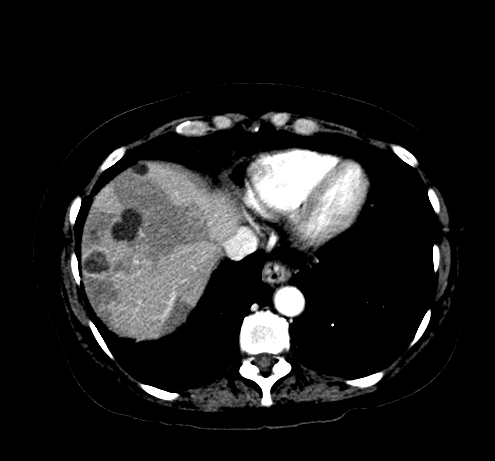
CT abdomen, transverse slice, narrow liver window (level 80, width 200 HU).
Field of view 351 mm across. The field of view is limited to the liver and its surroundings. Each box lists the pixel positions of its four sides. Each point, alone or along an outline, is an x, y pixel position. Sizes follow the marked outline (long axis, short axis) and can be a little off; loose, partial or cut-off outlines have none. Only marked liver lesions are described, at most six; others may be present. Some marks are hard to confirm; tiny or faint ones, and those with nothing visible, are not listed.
FINDINGS: This slice shows four marked areas, which belong to three liver lesions. (1a) Oval hypoattenuating part, in the right lobe, at (127, 228). It is larger on the slices below. (1b) Hypoattenuating part, in the right hepatic lobe, at (97, 262). This slice passes near its upper end. (2) Hypoattenuating lesion, 10 by 9 mm, in the right lobe, anteriorly, abutting the liver capsule, outline (139, 162) (142, 162) (147, 166) (147, 172) (145, 174) (139, 174) (134, 170) (135, 165). (3) Hypoattenuating lesion, in the right lobe, at (123, 265). Part 1a is hypoattenuating to the liver parenchyma by about 70 HU (10 versus 80 HU). It is well defined.
IMPRESSION: Multiple liver lesions in the right lobe. All are hypoattenuating to the liver.